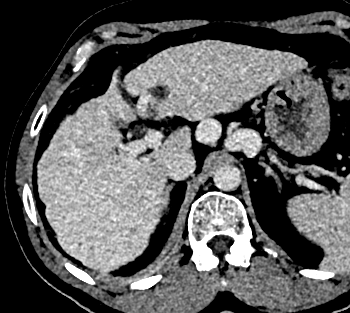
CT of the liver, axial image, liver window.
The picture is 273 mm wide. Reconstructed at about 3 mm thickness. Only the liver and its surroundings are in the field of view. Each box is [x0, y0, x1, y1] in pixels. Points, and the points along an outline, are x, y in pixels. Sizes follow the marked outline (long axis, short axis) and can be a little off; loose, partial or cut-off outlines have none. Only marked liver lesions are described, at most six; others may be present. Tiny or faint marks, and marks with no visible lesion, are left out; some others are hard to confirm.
This slice shows a round hypoattenuating focal lesion in the liver, about 15 x 12 mm. Its attenuation is about 30 HU; the adjacent liver is about 110 HU. Its bounding box is [150, 85, 167, 100].